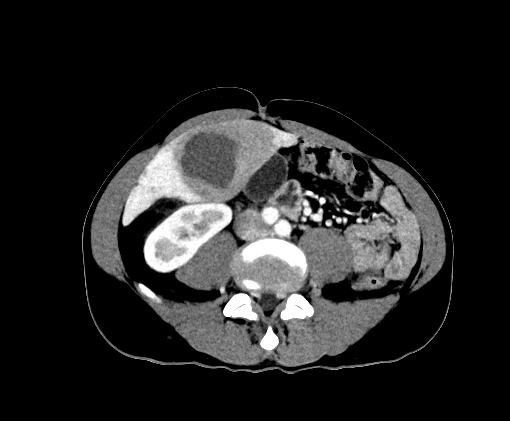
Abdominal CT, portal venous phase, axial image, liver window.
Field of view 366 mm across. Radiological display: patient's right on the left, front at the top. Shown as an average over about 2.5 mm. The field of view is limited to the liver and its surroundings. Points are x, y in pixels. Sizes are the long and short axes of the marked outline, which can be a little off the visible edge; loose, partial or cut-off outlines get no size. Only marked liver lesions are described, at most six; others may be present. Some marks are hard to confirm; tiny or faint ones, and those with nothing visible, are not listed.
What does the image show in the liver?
A large hypoattenuating, poorly enhancing mass is seen in the liver.
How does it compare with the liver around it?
It measures about 50 HU against about 80 HU in the liver around it.
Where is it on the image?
Position: (209, 161).